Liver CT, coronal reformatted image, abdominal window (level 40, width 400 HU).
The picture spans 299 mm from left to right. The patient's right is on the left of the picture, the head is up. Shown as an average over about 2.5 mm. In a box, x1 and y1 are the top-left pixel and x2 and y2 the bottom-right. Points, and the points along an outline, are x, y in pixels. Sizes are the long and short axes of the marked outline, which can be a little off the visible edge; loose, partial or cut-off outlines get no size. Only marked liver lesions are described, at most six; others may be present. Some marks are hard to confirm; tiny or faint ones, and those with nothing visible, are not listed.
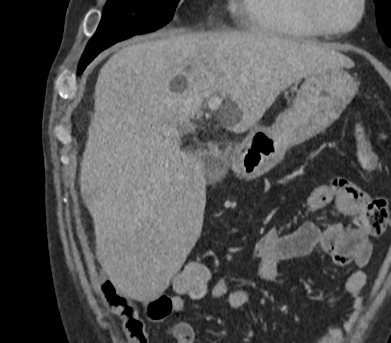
{"findings": "At least four marked liver lesions are seen on this plane. (1) Rounded hypoattenuating lesion, 2.2 x 1.9 cm, in the left lobe, subcapsular, outline 227,98 235,102 242,113 240,121 234,126 222,125 218,117 220,107. (2) Rounded hypoattenuating focal lesion, 1.6 x 1.4 cm, in the left lobe, outline 177,75 185,76 188,82 187,88 182,92 174,92 170,88 170,81 173,77. (3) Hypoattenuating lesion in the right lobe, subcapsular, at (90, 193). This plane passes near its edge. (4) Hypoattenuating focal lesion, 0.6 cm, in the left lobe, within x1=185 y1=65 x2=191 y2=71. At this size, lesion 4 is too small to characterize.", "appearance": "Lesion 1 is hypoattenuating to the liver parenchyma by about 60 HU (5 versus 65 HU). It is well circumscribed.", "impression": "Multiple liver lesions in both lobes. All are hypoattenuating to the liver."}